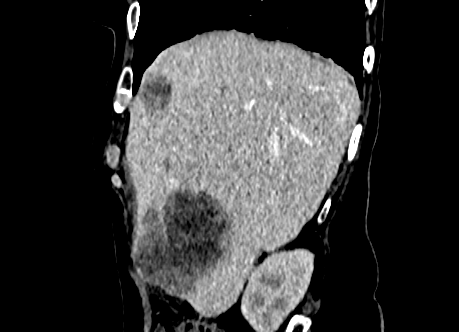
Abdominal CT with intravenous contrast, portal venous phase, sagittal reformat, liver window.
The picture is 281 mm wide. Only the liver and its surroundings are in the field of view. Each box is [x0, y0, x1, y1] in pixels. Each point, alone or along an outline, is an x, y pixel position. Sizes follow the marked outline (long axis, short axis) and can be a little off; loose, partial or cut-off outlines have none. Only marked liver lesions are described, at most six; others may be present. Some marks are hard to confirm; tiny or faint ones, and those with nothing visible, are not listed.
Two focal liver lesions are marked on this plane. (1) 6.6 x 5.4 cm hypoattenuating, poorly enhancing mass lesion in the right lobe, within [134, 190, 229, 293]. (2) 2.3 x 1.8 cm hypoattenuating lesion in the right lobe, within [141, 75, 170, 110]. Lesion 1 is hypoattenuating to the liver parenchyma by about 55 HU (45 versus 100 HU).